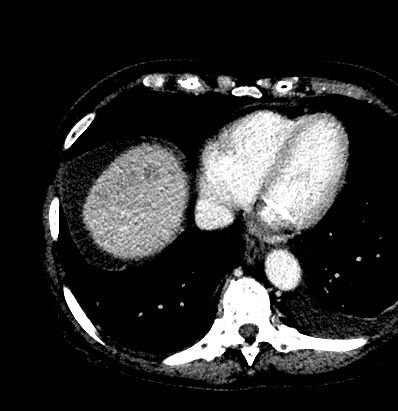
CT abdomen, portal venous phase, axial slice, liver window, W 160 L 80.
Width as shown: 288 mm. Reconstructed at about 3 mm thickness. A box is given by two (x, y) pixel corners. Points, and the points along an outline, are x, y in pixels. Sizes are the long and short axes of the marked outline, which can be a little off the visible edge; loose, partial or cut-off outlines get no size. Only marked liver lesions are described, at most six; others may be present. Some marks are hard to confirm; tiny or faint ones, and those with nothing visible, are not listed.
A rounded hypoattenuating lesion is seen in the liver; it measures about 13 by 12 mm on this slice. It measures about 80 HU against about 100 HU in the liver around it. Its edge follows (149, 165) (153, 165) (158, 170) (159, 178) (155, 181) (149, 181) (144, 176) (144, 169).